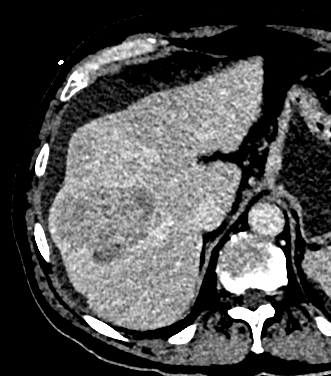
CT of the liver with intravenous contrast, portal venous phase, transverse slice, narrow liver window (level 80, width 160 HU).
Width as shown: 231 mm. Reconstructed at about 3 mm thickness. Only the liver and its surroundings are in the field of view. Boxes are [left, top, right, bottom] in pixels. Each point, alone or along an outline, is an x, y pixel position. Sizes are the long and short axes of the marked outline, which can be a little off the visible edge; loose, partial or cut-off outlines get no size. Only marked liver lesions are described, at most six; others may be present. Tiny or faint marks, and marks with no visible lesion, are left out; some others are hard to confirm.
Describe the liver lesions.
There is a hypoattenuating mass in the right lobe, measuring about 72 by 52 mm.
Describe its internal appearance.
Its attenuation is about 90 HU; the adjacent liver is about 110 HU.
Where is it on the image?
Outline: 133,186 142,187 151,195 155,205 155,213 146,226 144,236 129,245 119,258 108,263 97,262 93,257 93,248 85,245 73,245 58,235 56,228 56,205 63,197 67,195 80,195 95,189 111,190.